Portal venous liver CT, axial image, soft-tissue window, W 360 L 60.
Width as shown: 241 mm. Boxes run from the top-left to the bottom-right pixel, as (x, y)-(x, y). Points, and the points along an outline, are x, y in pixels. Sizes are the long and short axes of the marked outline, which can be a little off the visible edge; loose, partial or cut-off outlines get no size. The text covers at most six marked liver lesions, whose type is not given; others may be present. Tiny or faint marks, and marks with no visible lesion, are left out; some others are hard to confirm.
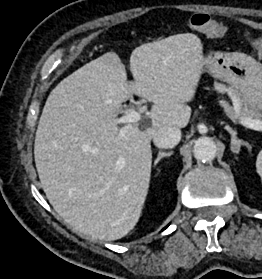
Findings: There is a hypoattenuating lesion in the right liver lobe, measuring about 1.5 x 1.1 cm. It measures about 5 HU against about 110 HU in the liver around it. It is well circumscribed. Location on the image: (138, 118)-(151, 130).
IMPRESSION: Hypoattenuating lesion in the right liver lobe, 1.5 cm on this slice.